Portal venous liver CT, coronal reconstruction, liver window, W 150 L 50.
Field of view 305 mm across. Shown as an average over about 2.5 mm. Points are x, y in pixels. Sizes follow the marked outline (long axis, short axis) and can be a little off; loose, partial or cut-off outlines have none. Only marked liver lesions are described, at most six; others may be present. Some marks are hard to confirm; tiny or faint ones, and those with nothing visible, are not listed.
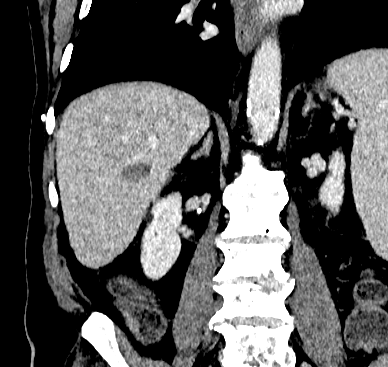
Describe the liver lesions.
This plane shows an oval hypoattenuating, poorly enhancing focal lesion in the right liver lobe, about 2.3 x 1.4 cm.
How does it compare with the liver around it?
It measures about 45 HU against about 75 HU in the liver around it.